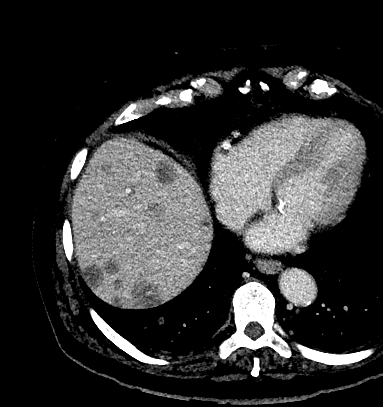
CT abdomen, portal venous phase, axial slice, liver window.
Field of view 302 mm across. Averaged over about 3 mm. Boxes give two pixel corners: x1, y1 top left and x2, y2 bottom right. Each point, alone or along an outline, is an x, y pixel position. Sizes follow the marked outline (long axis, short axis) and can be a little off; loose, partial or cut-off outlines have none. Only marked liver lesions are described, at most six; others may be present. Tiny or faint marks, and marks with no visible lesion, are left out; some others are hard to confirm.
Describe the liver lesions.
There are at least six marked areas on this slice; they are parts of at least four liver lesions. (1a) Poorly enhancing, hypoattenuating part, in the right lobe, posteriorly, subcapsular, at (144, 294). This slice passes near its upper end. (1b) Lobulated poorly enhancing, hypoattenuating part in the right lobe, posteriorly, subcapsular, at (93, 275). It is larger on the slices below. (2a) Rounded hypoattenuating, poorly enhancing part, in the liver, at (165, 172). This slice passes near its lower end. (2b) Hypoattenuating part in the right hepatic lobe, at (155, 208). This slice passes near its lower end. (3) Hypoattenuating lesion, 0.7 cm, in the liver, within x1=201 y1=219 x2=208 y2=226. (4) 0.5 cm hypoattenuating lesion in the right lobe, posteriorly, within x1=115 y1=280 x2=119 y2=286. At this size, lesion 4 is too small to characterize.
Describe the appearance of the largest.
Part 1a is hypoattenuating to the liver parenchyma by about 35 HU (60 versus 95 HU).